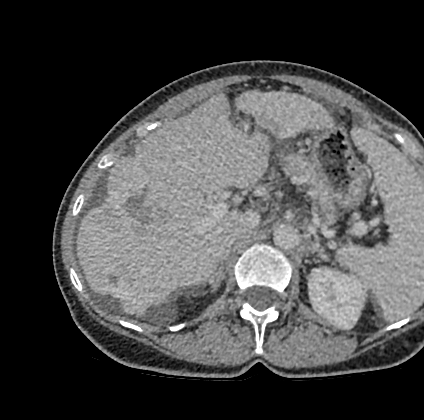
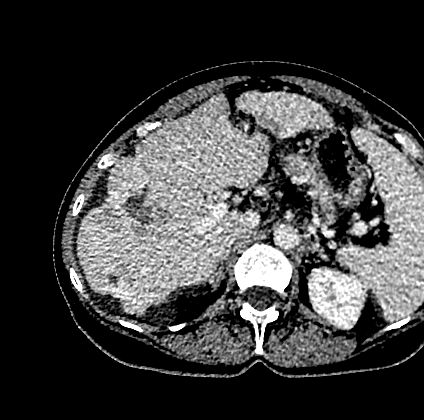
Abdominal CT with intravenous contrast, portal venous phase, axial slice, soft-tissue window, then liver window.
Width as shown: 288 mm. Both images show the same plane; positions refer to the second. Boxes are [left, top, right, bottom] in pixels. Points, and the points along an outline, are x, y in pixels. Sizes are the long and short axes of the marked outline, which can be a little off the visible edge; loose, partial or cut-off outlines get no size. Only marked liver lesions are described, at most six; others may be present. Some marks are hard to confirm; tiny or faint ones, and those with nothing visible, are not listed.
FINDINGS: There are three marked areas on this slice; they are parts of two liver lesions. (1a) Hypoattenuating part, in the right hepatic lobe, at (147, 217). It is larger on the slices above. (2) Hypoattenuating lesion in the right lobe, at (113, 278). It is larger on the slices below. (1b) Hypoattenuating part in the right hepatic lobe, at (111, 214). It is larger on the slices above. Part 1a measures about 70 HU against about 95 HU in the liver around it. It is partially enhancing, ranging from about 30 to 105 HU.
Summary: Multiple liver lesions in the right lobe. All are hypoattenuating to the liver.